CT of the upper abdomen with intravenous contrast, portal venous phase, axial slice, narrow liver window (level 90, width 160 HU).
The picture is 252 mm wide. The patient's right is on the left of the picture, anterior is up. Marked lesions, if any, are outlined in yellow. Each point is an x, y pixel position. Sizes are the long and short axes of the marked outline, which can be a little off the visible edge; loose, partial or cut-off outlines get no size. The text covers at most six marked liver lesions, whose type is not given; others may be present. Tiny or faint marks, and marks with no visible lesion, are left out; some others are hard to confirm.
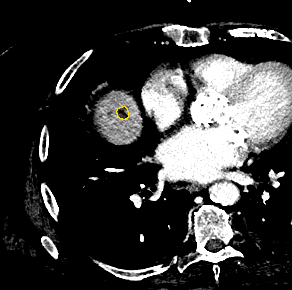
- Findings: Rounded hypoattenuating lesion in the right lobe, about 10 x 10 mm.
- Appearance: It is hypoattenuating to the liver parenchyma by about 80 HU (25 versus 105 HU). It is well defined.
- Impression: Rounded hypoattenuating lesion in the right lobe, up to 1.0 cm here.